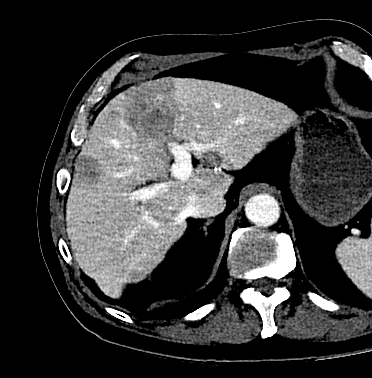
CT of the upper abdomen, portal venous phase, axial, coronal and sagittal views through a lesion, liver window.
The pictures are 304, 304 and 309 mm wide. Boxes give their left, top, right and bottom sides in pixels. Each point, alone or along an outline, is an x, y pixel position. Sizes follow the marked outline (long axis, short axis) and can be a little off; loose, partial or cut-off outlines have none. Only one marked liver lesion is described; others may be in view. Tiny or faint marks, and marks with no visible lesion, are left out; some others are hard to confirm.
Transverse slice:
A round hypoattenuating lesion is seen in the liver; it measures about 51 x 45 mm on this slice. It is hypoattenuating to the liver parenchyma by about 25 HU (90 versus 115 HU). Its outline runs through (166, 79) (170, 80) (173, 83) (173, 89) (170, 94) (178, 108) (178, 114) (175, 118) (173, 129) (171, 133) (167, 136) (158, 138) (145, 137) (140, 134) (128, 122) (125, 113) (126, 96) (132, 89) (140, 85) (158, 82).
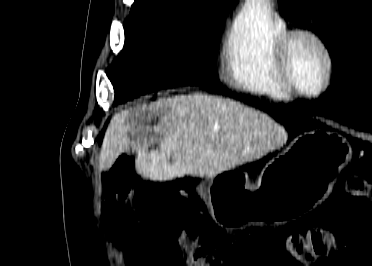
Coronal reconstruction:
It lies at (146, 127).
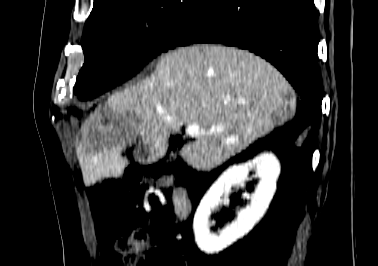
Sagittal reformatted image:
56 x 40 mm. Its edge follows (103, 104) (106, 107) (111, 107) (112, 110) (134, 110) (139, 116) (138, 137) (134, 143) (128, 143) (122, 149) (92, 149) (89, 152) (87, 147) (75, 138) (82, 131) (88, 116) (91, 116).
Summary: Round hypoattenuating lesion in the liver.